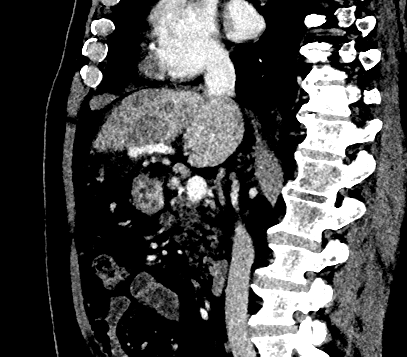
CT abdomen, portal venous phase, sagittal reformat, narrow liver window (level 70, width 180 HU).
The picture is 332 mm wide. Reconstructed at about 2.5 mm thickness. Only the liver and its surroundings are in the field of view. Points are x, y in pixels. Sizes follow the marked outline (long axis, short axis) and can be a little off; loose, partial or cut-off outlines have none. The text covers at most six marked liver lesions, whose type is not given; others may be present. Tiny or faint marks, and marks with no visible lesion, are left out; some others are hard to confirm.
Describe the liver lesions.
Slightly hypoattenuating lesion in the left hepatic lobe.
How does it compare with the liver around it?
It is hypoattenuating to the liver parenchyma by about 15 HU (65 versus 80 HU).
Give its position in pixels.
Position: (146, 123).